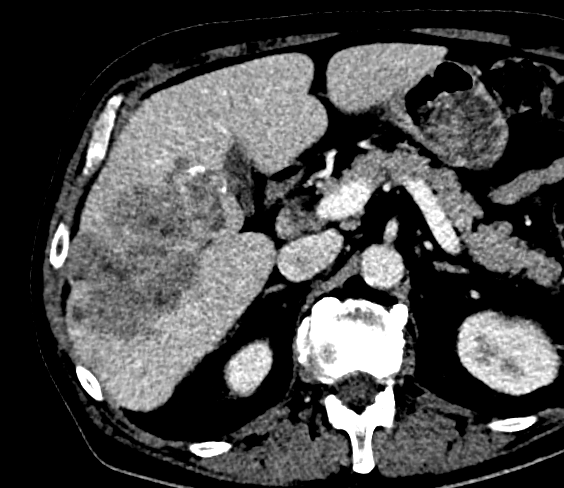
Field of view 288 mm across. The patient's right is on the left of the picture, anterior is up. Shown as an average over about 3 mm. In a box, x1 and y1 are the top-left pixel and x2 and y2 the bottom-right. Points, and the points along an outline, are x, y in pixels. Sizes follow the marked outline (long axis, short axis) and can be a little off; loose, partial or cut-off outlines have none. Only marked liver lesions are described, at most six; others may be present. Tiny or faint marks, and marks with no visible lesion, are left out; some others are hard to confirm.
CT abdomen with intravenous contrast, portal venous phase, transverse slice, liver window.
Description: Hypoattenuating mass lesion in the right lobe, about 108 x 61 mm. It is hypoattenuating to the liver parenchyma by about 35 HU (70 versus 105 HU). Its edge follows 180,158 224,174 236,205 226,226 200,251 196,283 172,311 157,318 147,337 123,341 75,322 70,308 84,291 69,276 74,240 82,233 106,235 105,210 115,197 140,185 162,188.
IMPRESSION: Hypoattenuating mass lesion, 10.8 cm, in the right lobe.